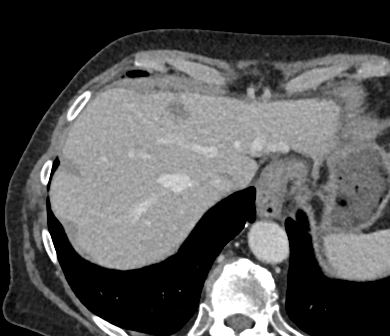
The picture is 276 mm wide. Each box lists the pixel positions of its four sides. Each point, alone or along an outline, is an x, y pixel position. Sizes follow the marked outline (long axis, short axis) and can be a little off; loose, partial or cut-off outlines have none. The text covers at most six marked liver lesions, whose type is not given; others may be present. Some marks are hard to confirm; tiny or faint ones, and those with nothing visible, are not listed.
Portal venous CT of the liver, axial image, soft-tissue window, W 400 L 50.
FINDINGS: Rounded poorly enhancing, hypoattenuating lesion in the liver, about 18 x 15 mm. It measures about 60 HU against about 105 HU in the liver around it. Outline: (173, 100) (179, 100) (185, 105) (189, 112) (189, 116) (186, 119) (175, 122) (170, 117) (166, 106).
IMPRESSION: Rounded poorly enhancing, hypoattenuating lesion in the liver, 1.8 cm on this slice.